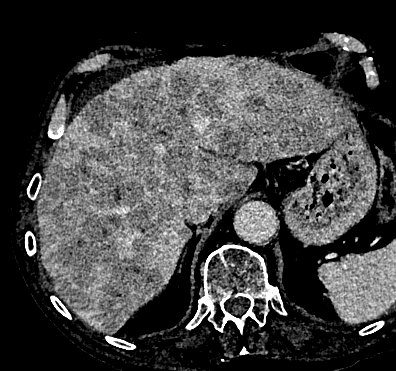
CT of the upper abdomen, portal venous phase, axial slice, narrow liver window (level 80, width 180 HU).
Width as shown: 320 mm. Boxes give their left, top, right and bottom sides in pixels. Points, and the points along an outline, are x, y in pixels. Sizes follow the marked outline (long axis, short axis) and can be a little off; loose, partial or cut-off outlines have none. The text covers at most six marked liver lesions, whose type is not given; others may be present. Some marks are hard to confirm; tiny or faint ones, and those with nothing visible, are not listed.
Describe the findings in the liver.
One marked liver lesion appears as at least three separate parts on this slice. (1a) Large hypoattenuating part in the liver, at (153, 111). (1b) Large hypoattenuating part, in the right hepatic lobe, at (84, 257). (1c) Hypoattenuating part, in the right liver lobe, at (71, 148).
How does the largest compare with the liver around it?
Part 1a measures about 70 HU against about 90 HU in the liver around it. It could be a cluster of lesions or two adjacent lesions that have merged.